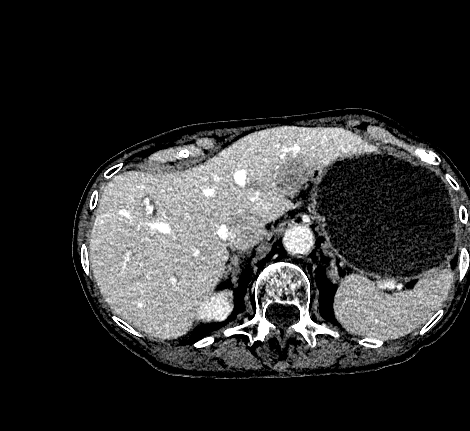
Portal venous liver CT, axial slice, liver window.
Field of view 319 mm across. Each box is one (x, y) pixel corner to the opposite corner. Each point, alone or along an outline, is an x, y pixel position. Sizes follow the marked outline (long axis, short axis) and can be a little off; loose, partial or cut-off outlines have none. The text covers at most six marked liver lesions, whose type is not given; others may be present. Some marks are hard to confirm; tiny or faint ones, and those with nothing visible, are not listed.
On this image: There is a hypoattenuating focal lesion in the liver, measuring about 28 by 22 mm. It measures about 85 HU against about 110 HU in the liver around it. Its outline runs through 290,157 300,157 312,167 310,175 305,184 294,194 287,194 276,184 276,177 281,165.
Impression: Hypoattenuating focal lesion, 2.8 cm, in the liver.